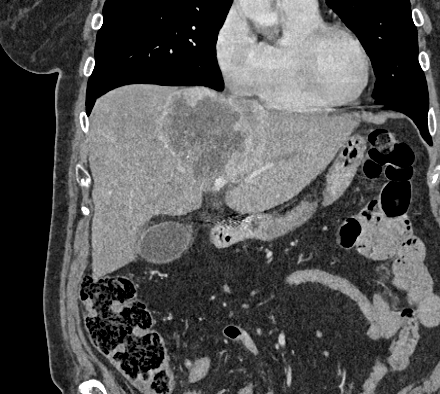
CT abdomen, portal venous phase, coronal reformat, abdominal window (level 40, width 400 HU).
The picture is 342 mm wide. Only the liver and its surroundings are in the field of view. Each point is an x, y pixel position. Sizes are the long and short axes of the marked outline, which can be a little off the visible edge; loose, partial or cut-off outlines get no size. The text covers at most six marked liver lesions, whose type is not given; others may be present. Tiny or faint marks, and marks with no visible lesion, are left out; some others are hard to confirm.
- Findings: There is a large hypoattenuating mass lesion in the liver.
- Appearance: Its attenuation is about 40 HU; the adjacent liver is about 80 HU. It enhances only in part, measuring from about 15 to 100 HU. Its outline is notched, as when neighboring lesions touch.
- Position: It lies at (209, 132).
- Impression: Large hypoattenuating mass lesion in the liver.